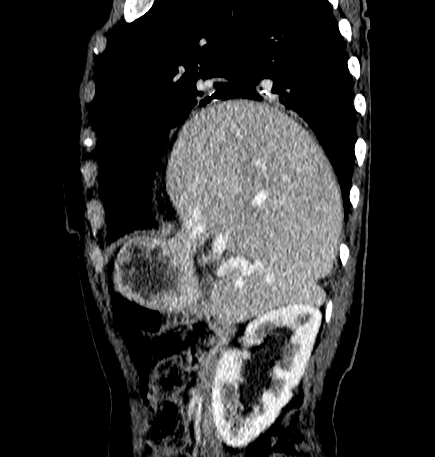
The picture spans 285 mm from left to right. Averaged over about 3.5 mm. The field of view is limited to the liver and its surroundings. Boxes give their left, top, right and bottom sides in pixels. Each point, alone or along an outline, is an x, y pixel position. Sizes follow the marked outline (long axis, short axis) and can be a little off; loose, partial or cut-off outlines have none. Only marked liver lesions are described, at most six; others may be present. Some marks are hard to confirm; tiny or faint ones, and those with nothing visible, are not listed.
Portal venous abdominal CT, sagittal reformatted image, liver window.
This plane shows a hypoattenuating lesion in the liver, about 48 by 36 mm. It is hypoattenuating to the liver parenchyma by about 50 HU (45 versus 95 HU). It is partially enhancing, ranging from about 25 to 80 HU. Its outline runs through (140, 237) (147, 238) (154, 245) (160, 246) (164, 253) (169, 255) (174, 265) (179, 269) (179, 294) (167, 302) (147, 302) (146, 300) (139, 299) (128, 291) (121, 283) (119, 271) (120, 255) (128, 241).